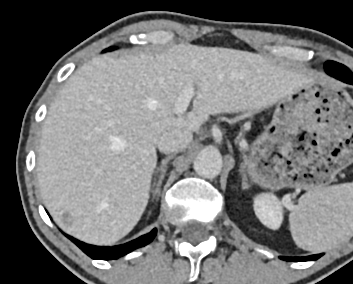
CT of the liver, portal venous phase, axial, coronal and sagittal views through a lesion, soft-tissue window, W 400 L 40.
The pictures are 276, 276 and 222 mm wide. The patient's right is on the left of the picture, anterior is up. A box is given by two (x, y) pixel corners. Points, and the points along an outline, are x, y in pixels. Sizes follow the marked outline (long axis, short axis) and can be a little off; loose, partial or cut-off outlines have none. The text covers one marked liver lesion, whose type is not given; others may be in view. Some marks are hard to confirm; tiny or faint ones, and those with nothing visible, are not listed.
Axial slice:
There is a rounded hypoattenuating focal lesion in the right hepatic lobe, posteriorly, measuring about 1.2 x 1.0 cm. It measures about 70 HU against about 115 HU in the liver around it. It lies within (60, 212)-(73, 225).
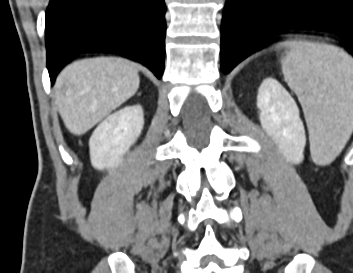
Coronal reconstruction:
It lies at (66, 86).
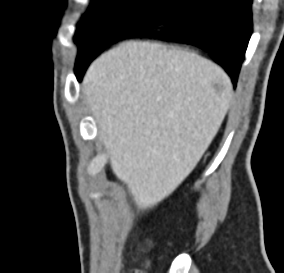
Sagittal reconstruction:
1.1 x 1.0 cm. It lies within (212, 79)-(225, 92).
Conclusion: Rounded hypoattenuating focal lesion in the right hepatic lobe.